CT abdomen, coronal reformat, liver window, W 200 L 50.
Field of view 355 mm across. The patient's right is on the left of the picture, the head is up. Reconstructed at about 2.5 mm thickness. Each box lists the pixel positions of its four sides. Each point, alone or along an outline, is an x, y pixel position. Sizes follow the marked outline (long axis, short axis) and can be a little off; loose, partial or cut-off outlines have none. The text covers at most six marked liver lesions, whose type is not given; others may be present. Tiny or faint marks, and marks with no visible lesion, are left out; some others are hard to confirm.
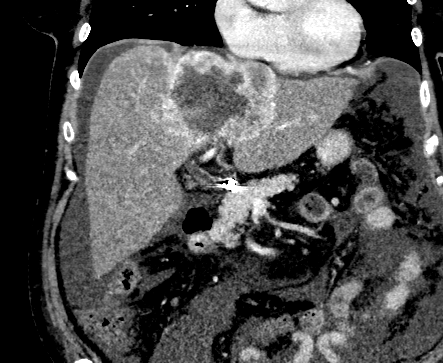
This plane shows two marked areas that join into one lesion outside it. (1a) Large heterogeneous part, mainly in the left lobe, at (211, 98). (1b) Faintly hypoattenuating part, in the liver, at (150, 64). Part 1a is heterogeneous, ranging from about 10 to 105 HU.